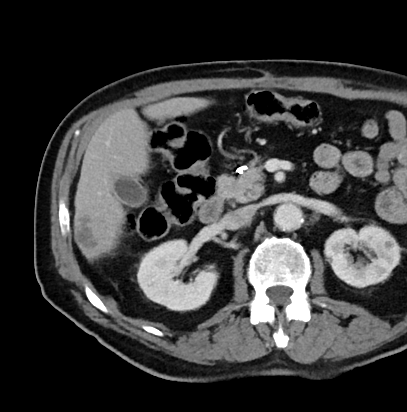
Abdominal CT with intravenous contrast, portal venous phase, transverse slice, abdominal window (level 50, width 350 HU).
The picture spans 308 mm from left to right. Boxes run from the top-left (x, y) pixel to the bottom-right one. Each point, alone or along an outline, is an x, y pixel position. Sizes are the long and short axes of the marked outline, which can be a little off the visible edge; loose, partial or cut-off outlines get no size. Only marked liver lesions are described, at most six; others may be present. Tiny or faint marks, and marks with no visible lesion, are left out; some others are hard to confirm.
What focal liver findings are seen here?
There is a poorly enhancing, hypoattenuating lesion in the right lobe, abutting the liver capsule. This slice passes near its lower end.
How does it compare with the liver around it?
It measures about 40 HU against about 85 HU in the liver around it.
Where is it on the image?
Location on the image: (85, 237).